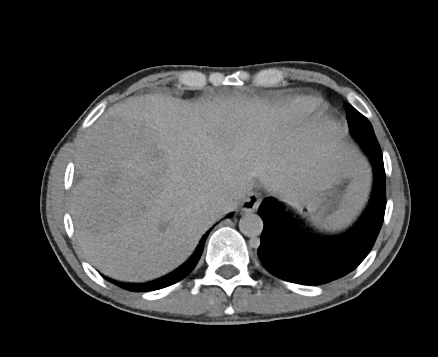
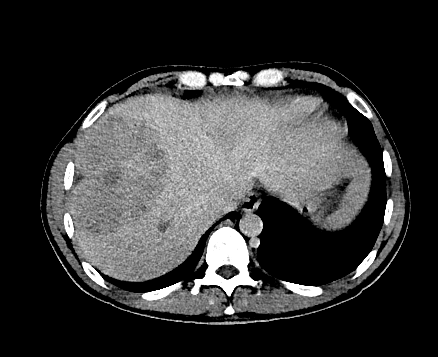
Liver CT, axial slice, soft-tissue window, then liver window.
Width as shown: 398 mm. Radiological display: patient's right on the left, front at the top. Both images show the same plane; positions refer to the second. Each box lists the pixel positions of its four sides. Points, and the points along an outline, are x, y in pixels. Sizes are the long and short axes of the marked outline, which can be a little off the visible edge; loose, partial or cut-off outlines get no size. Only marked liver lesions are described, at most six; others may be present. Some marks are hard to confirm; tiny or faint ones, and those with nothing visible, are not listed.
At least two marked liver lesions are seen on this slice. (1) Ovoid mildly hypoattenuating lesion, 11.3 x 8.0 cm, mostly in the right hepatic lobe, within left=76, top=115, right=167, bottom=234. (2) Oval hypoattenuating lesion, 1.3 x 0.9 cm, in the right hepatic lobe, within left=158, top=220, right=169, bottom=231. Lesion 1's attenuation is about 65 HU; the adjacent liver is about 75 HU.